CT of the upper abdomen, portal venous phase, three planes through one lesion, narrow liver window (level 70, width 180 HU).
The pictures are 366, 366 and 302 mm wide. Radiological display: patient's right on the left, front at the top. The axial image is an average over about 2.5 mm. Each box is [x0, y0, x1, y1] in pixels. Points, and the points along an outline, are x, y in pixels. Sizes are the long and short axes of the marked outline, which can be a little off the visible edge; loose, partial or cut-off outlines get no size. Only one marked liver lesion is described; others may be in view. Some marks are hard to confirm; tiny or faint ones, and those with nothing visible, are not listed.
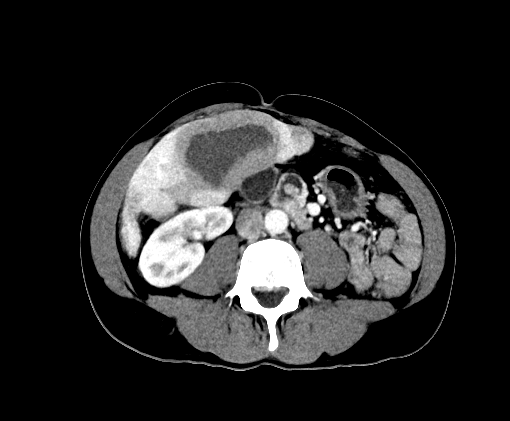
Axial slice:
This slice shows a large hypoattenuating lesion in the liver. It lies at (211, 153).
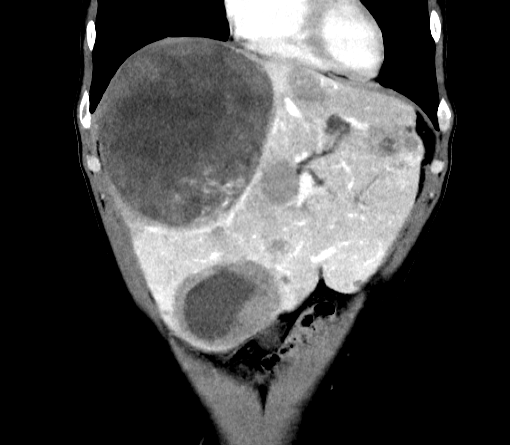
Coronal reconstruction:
77 by 51 mm. Outline: 239,261 256,262 273,272 278,283 280,296 278,308 266,323 257,327 236,331 229,335 228,338 216,339 209,342 208,340 194,336 176,315 175,296 178,287 186,278 195,276 196,274 206,273 218,264 229,264.
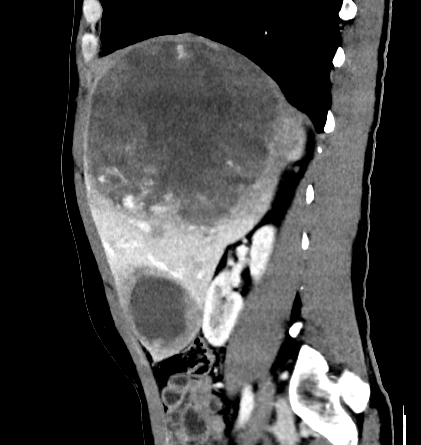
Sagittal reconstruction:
62 by 46 mm. Its outline runs through 136,268 147,268 171,279 186,291 196,310 196,320 192,321 190,331 184,332 184,338 178,338 169,345 162,345 158,342 149,342 135,326 131,326 133,318 121,282 128,272.
IMPRESSION: Large hypoattenuating lesion in the liver.